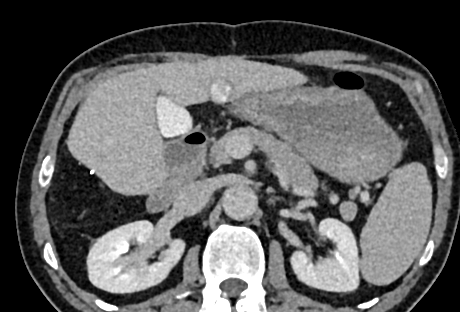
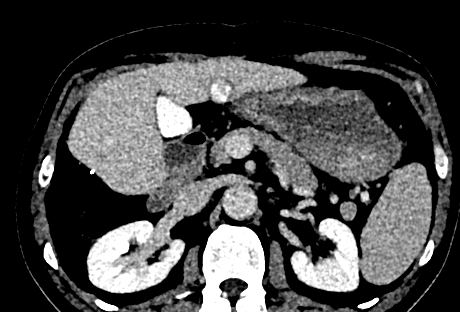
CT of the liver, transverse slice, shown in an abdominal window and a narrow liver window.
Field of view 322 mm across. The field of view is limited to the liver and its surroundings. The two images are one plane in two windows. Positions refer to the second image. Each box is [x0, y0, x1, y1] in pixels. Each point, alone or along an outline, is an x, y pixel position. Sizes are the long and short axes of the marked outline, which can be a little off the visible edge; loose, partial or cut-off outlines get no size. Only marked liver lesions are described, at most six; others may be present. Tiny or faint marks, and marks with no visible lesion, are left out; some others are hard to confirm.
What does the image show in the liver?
Hyperattenuating focal lesion in the left hepatic lobe, subcapsular, about 16 by 15 mm.
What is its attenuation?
It is hyperattenuating to the liver parenchyma by about 35 HU (135 versus 100 HU).
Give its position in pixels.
Position: [211, 81, 230, 102].